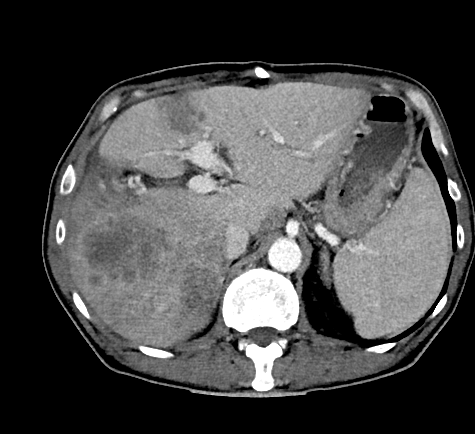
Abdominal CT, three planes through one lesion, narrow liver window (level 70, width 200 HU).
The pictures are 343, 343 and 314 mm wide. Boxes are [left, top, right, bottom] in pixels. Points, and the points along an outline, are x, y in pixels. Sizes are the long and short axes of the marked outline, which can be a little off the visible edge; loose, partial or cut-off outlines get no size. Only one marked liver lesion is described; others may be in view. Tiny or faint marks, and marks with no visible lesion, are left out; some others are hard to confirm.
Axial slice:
There is a hypoattenuating mass lesion in the liver. It measures about 65 HU against about 90 HU in the liver around it. Position: (180, 109).
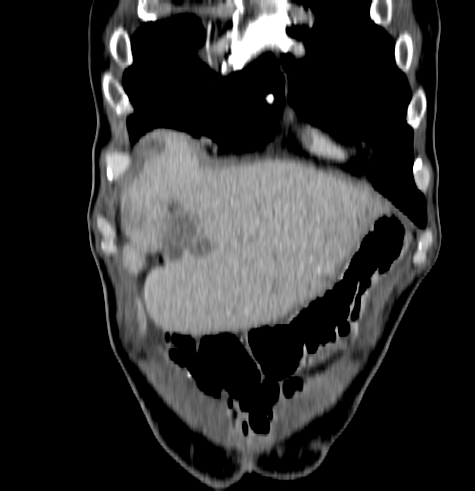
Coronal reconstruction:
48 by 33 mm. Its edge follows 169,201 178,201 181,208 195,214 202,234 211,242 212,248 208,255 204,255 203,258 182,255 181,258 176,258 175,262 165,255 161,248 159,228.
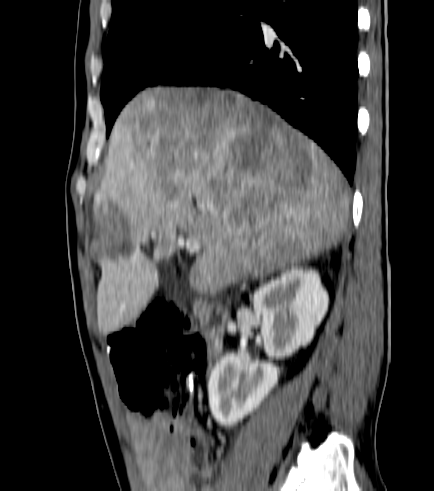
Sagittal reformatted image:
43 by 33 mm. Its outline runs through 108,201 114,201 117,207 124,214 127,214 129,224 132,228 133,252 131,255 118,255 117,258 107,258 106,255 98,255 95,249 92,248 87,227 88,214 94,208 98,208 99,204 107,204.
IMPRESSION: Hypoattenuating mass lesion in the liver.